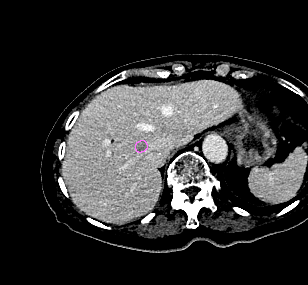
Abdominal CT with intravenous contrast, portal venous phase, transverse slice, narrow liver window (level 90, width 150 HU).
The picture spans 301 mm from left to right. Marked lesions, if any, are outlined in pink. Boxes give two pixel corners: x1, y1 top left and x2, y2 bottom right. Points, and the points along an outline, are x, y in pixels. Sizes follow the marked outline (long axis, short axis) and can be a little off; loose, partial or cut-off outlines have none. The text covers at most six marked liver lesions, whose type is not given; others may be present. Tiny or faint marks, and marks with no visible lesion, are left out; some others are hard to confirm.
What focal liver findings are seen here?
This slice shows a rounded hypoattenuating lesion in the right liver lobe, about 11 x 10 mm.
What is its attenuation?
It is hypoattenuating to the liver parenchyma by about 25 HU (85 versus 110 HU).